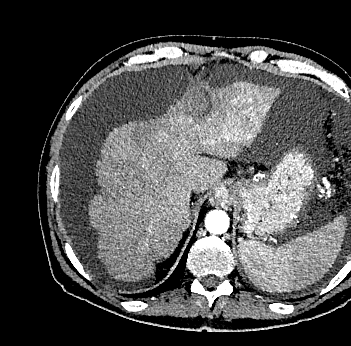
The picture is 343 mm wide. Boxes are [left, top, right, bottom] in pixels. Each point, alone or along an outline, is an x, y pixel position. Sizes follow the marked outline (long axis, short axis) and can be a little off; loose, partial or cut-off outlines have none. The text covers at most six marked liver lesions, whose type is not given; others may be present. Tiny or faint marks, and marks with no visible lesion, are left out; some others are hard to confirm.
CT abdomen, transverse slice, narrow liver window (level 40, width 160 HU).
{"findings": "Rounded mildly hypoattenuating lesion in the left hepatic lobe, about 33 x 32 mm.", "appearance": "Its attenuation is about 40 HU; the adjacent liver is about 55 HU.", "position": "Its outline runs through 195,88 205,89 209,92 212,99 213,106 211,114 202,120 196,120 192,117 186,115 182,110 181,101 184,94 189,90.", "impression": "Rounded mildly hypoattenuating lesion in the left hepatic lobe, up to 3.3 cm here."}